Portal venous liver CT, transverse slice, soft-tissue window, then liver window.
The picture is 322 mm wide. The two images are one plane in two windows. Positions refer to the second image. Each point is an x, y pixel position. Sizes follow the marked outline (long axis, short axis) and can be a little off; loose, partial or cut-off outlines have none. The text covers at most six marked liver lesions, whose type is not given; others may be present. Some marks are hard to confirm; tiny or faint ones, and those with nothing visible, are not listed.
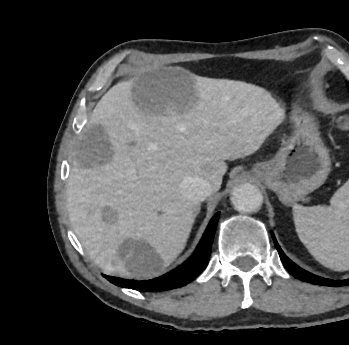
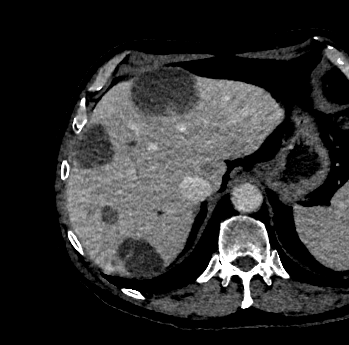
On this image: This slice shows at least six marked liver lesions. (1) 64 by 47 mm hypoattenuating, poorly enhancing lesion in the liver, at (162, 91). (2) Rounded poorly enhancing, hypoattenuating lesion, 45 by 40 mm, in the right liver lobe, at (92, 148). (3) Oval hypoattenuating lesion, 47 by 34 mm, in the right lobe, toward the back, subcapsular, at (141, 260). (4) 18 by 16 mm round poorly enhancing, hypoattenuating focal lesion in the right liver lobe, at (110, 216). (5) Hypoattenuating lesion in the liver, at (208, 168). It is larger on the slices below. (6) Hypoattenuating lesion, 3 mm, in the right lobe, at (160, 213). Lesion 6 is too small to characterize. Lesion 1 is hypoattenuating to the liver parenchyma by about 60 HU (45 versus 105 HU).
Summary: Multiple liver lesions in both lobes, up to 6.4 cm here. All are hypoattenuating to the liver.